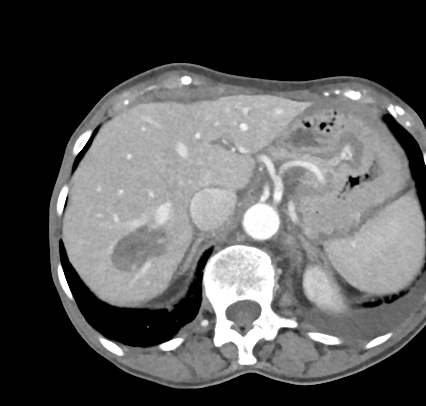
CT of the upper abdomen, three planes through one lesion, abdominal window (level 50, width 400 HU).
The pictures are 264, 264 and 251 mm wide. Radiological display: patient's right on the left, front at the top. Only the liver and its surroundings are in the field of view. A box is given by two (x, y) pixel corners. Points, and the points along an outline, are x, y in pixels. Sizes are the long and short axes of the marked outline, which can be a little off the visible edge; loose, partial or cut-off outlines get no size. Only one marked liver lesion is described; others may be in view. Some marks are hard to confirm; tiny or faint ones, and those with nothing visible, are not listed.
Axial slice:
There is an oval hypoattenuating mass lesion in the right liver lobe, measuring about 3.7 x 2.2 cm. It is hypoattenuating to the liver parenchyma by about 70 HU (55 versus 125 HU). It is well circumscribed. Its edge follows (140, 227) (160, 230) (163, 232) (166, 240) (165, 250) (160, 255) (147, 260) (137, 269) (129, 271) (121, 270) (117, 268) (111, 260) (114, 246) (121, 237).
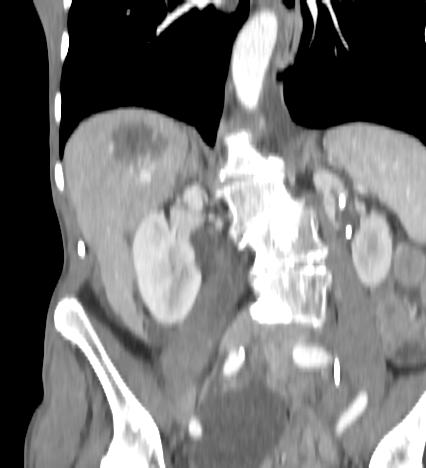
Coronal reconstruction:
3.4 x 2.8 cm. Its outline runs through (126, 121) (143, 121) (144, 125) (148, 125) (148, 128) (152, 129) (155, 137) (164, 137) (164, 152) (161, 153) (161, 156) (157, 157) (157, 161) (139, 161) (138, 165) (122, 165) (121, 161) (114, 161) (114, 145) (112, 140) (114, 129) (118, 129) (119, 125) (125, 125).
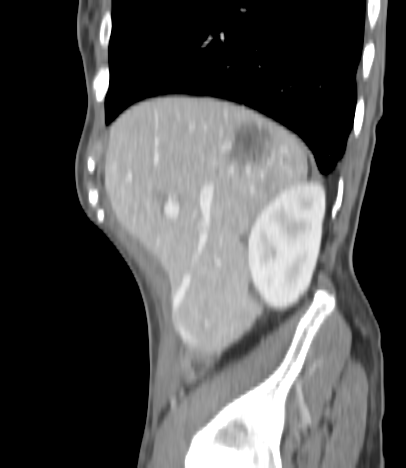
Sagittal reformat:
3.0 x 2.7 cm. Its edge follows (242, 121) (254, 121) (254, 124) (260, 125) (261, 129) (268, 129) (271, 137) (271, 144) (270, 152) (268, 153) (268, 156) (264, 157) (264, 161) (255, 161) (254, 165) (235, 165) (234, 161) (230, 161) (229, 153) (232, 148) (235, 129) (237, 128) (237, 125) (242, 124).
Conclusion: The lesion is 3.5 x 2.8 x 2.8 cm in extent (transverse x anteroposterior x craniocaudal), about 12 mL.